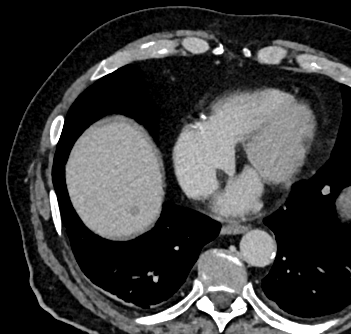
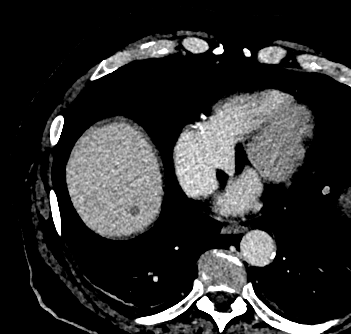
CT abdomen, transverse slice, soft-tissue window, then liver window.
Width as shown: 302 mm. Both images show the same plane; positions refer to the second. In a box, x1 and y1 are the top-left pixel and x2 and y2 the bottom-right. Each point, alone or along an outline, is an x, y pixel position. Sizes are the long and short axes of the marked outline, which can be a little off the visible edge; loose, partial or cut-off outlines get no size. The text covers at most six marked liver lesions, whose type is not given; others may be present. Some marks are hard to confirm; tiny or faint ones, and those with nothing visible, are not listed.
FINDINGS: This slice shows a round hypoattenuating lesion in the right hepatic lobe, about 11 x 10 mm. It measures about 70 HU against about 110 HU in the liver around it. Outline: 132,205 136,205 139,208 139,212 136,215 131,215 128,212 128,209.
Impression: Round hypoattenuating lesion in the right hepatic lobe, up to 1.1 cm here.